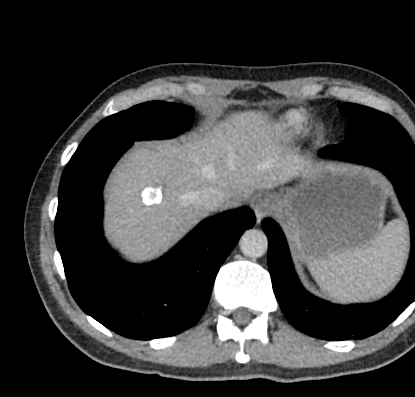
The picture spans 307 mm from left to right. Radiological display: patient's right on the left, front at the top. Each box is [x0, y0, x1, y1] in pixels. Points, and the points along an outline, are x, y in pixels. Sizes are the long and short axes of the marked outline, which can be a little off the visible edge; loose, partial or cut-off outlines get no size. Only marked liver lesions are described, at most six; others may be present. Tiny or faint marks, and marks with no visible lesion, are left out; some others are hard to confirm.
CT of the liver with intravenous contrast, portal venous phase, axial image, soft-tissue window.
This slice shows a rounded markedly hyperattenuating focal lesion in the right lobe, about 1.5 x 1.4 cm. A markedly hyperattenuating focus of over 500 HU lies within it at (145, 194). Outline: 150,186 157,187 161,192 160,200 156,203 145,203 142,199 142,191 146,187.